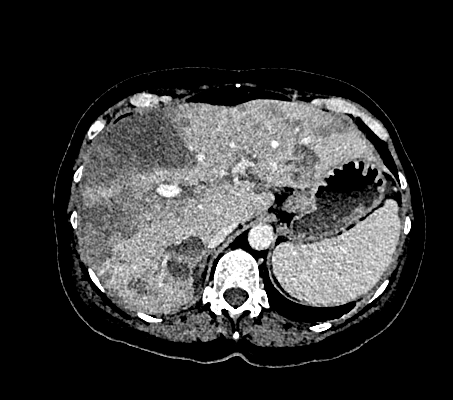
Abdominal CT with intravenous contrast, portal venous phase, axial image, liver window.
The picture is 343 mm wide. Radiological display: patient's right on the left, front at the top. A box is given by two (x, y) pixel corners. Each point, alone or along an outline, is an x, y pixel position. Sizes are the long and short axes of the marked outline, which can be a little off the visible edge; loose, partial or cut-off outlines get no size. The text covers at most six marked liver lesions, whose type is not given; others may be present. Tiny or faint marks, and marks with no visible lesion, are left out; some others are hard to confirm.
This slice shows eight marked areas, which belong to five liver lesions. (1a) 86 by 52 mm poorly enhancing, hypoattenuating part in the liver, within (86, 110)-(195, 181). (1b) Large lobulated hypoattenuating part, in the right liver lobe, at (100, 222). (1c) 36 by 26 mm oval poorly enhancing, hypoattenuating part in the liver, within (165, 237)-(204, 279). (2) Oval hypoattenuating lesion, 29 by 21 mm, in the left liver lobe, within (289, 144)-(318, 181). (3) 18 by 9 mm ovoid poorly enhancing, hypoattenuating focal lesion in the right lobe, toward the back, within (128, 279)-(150, 293). (4a) Hypoattenuating part, in the left liver lobe, at (341, 125). Part 1a's attenuation is about 40 HU; the adjacent liver is about 80 HU.